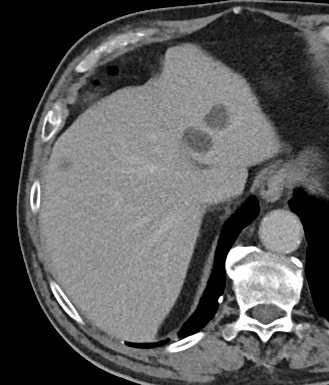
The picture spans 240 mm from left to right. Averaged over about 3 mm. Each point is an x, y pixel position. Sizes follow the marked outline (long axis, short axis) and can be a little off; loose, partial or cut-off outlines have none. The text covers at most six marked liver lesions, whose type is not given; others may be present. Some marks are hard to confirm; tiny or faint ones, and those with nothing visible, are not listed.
CT of the liver, transverse slice, soft-tissue window, W 400 L 50.
{"findings": "Three marked liver lesions are seen on this slice. (1) 2.3 x 1.6 cm oval hypoattenuating focal lesion in the liver, at (197, 140). (2) Rounded hypoattenuating focal lesion, 2.0 x 1.9 cm, mostly in the left hepatic lobe, at (218, 118). (3) 0.9 cm hypoattenuating lesion in the right hepatic lobe, at (64, 164).", "appearance": "Lesion 1 measures about 10 HU against about 80 HU in the liver around it. It is well circumscribed.", "impression": "Three liver lesions in both lobes, the largest 2.3 cm on this slice. All are hypoattenuating to the liver."}